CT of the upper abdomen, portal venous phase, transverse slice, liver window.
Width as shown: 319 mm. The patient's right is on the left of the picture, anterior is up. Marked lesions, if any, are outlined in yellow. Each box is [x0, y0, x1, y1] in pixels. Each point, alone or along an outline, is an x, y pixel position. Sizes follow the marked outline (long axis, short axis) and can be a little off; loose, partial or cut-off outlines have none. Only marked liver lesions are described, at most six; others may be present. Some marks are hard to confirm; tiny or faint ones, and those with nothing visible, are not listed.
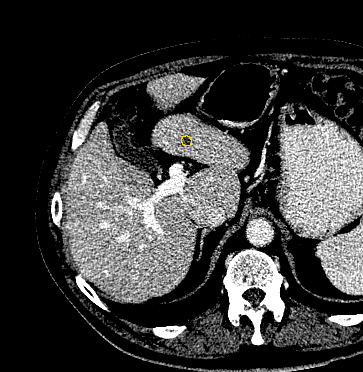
FINDINGS: There is a hypoattenuating focal lesion in the liver, measuring about 0.8 cm. At this size it is too small to characterize.
Impression: Hypoattenuating focal lesion, 8 mm, in the liver.